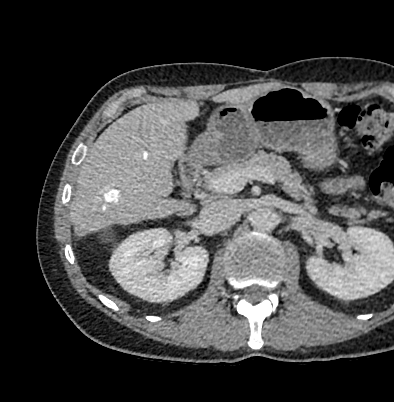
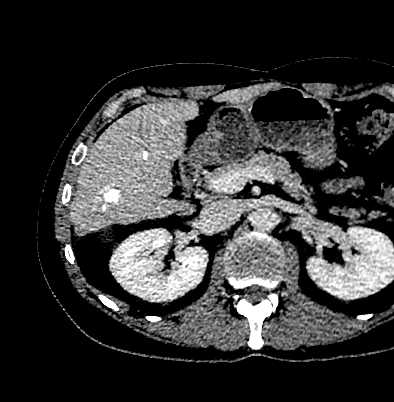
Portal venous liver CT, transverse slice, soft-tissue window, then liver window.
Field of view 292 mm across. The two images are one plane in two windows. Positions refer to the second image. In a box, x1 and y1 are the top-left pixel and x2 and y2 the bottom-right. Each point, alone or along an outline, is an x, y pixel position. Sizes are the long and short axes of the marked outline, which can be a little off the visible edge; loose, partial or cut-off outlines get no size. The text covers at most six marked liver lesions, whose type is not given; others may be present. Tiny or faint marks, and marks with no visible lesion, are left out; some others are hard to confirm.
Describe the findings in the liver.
Hyperattenuating lesion in the right liver lobe, about 10 x 9 mm.
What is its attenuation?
It measures about 235 HU against about 105 HU in the liver around it.
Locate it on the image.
Its edge follows 108,190 114,190 117,192 118,195 116,200 110,201 105,198 105,193.